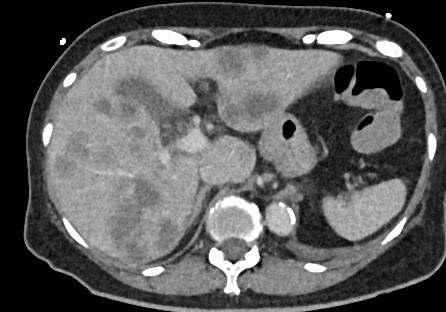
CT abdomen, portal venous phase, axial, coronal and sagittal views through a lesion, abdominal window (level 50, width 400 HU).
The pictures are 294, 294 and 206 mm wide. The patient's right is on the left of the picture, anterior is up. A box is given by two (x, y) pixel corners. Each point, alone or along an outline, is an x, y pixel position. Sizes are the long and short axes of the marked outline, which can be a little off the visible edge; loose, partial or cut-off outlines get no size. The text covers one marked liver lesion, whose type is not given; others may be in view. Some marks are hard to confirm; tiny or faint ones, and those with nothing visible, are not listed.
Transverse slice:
This slice shows an oval poorly enhancing, hypoattenuating lesion in the liver, about 40 x 21 mm. It is hypoattenuating to the liver parenchyma by about 50 HU (40 versus 90 HU). Its bounding box is (222, 91)-(280, 124).
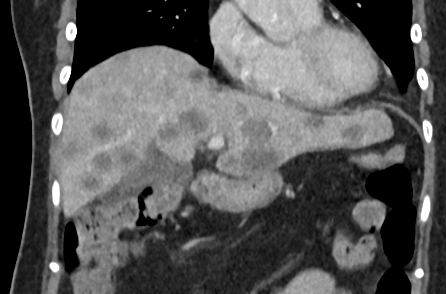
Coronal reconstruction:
51 x 38 mm overall. Its outline runs through (238, 105) (246, 106) (249, 117) (264, 118) (267, 121) (272, 132) (271, 143) (279, 151) (281, 156) (279, 163) (273, 169) (257, 179) (252, 179) (242, 173) (227, 169) (223, 164) (223, 159) (230, 155) (237, 155) (243, 149) (245, 144) (240, 129) (243, 118) (236, 111).
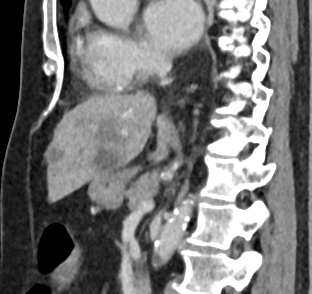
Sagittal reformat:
It lies at (107, 157).
Conclusion: Oval poorly enhancing, hypoattenuating lesion in the liver.